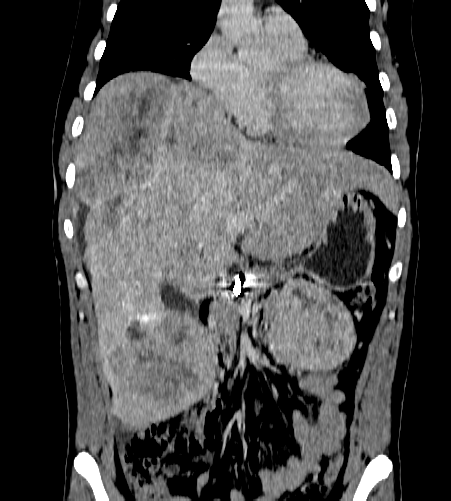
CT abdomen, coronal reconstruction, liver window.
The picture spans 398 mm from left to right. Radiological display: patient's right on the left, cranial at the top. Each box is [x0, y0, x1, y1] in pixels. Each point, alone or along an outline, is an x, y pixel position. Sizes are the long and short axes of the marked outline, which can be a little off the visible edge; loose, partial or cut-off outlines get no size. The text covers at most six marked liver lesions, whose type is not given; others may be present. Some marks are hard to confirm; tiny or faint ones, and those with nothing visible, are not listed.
- Findings: There are at least three marked areas on this plane; they are parts of at least two liver lesions. (1a) Large lobulated mildly hypoattenuating part mainly in the right lobe, at (124, 138). (2) Large hypoattenuating lesion in the right hepatic lobe, at (155, 372). (1b) Large heterogeneous part in the liver, at (209, 142).
- Appearance: Part 1a is hypoattenuating to the liver parenchyma by about 15 HU (65 versus 80 HU). It may consist of adjoining lesions.
- Impression: Multiple liver lesions.